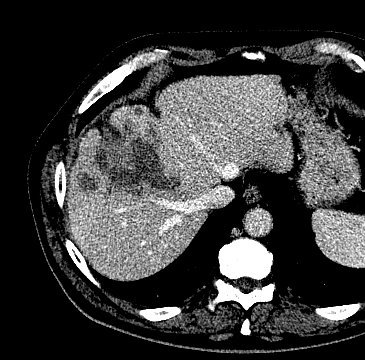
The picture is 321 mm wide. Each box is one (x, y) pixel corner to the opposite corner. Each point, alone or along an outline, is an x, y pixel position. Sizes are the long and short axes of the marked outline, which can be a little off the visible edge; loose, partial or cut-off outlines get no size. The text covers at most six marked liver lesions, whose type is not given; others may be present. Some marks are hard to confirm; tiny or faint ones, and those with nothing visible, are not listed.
Portal venous liver CT, axial image, liver window, W 160 L 80.
{"findings": "This slice shows two marked areas that join into one lesion outside it. (1a) Large hypoattenuating, poorly enhancing part, mostly in the right hepatic lobe, at (132, 164). (1b) Rounded poorly enhancing, hypoattenuating part, 10 x 9 mm, in the right hepatic lobe, anteriorly, outline 136,107 140,107 143,110 142,115 139,117 137,117 134,114 134,109.", "appearance": "Part 1a is hypoattenuating to the liver parenchyma by about 35 HU (55 versus 90 HU). Its outline is notched, as when neighboring lesions touch."}